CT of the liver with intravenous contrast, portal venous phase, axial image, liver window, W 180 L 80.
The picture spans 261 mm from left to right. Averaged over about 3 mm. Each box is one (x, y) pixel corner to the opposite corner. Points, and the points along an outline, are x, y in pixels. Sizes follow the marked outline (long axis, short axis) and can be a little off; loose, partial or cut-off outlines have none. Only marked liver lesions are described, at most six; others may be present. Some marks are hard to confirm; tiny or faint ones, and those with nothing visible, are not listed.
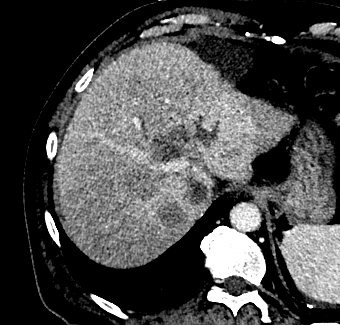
There are at least four marked areas on this slice; they are parts of at least three liver lesions. (1a) Hypoattenuating part in the liver, at (180, 142). It is larger on the slices below. (2) Hypoattenuating lesion, mostly in the right hepatic lobe, at (142, 182). (1b) Hypoattenuating part mainly in the right lobe, at (172, 214). It is larger on the slices below. (3) 23 x 18 mm ovoid hypoattenuating, poorly enhancing focal lesion in the liver, within (185, 176) to (208, 204). Part 1a is hypoattenuating to the liver parenchyma by about 40 HU (60 versus 100 HU). It is partially enhancing, ranging from about 30 to 90 HU.